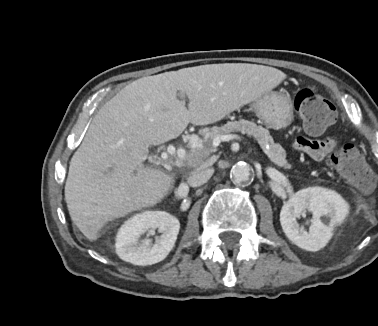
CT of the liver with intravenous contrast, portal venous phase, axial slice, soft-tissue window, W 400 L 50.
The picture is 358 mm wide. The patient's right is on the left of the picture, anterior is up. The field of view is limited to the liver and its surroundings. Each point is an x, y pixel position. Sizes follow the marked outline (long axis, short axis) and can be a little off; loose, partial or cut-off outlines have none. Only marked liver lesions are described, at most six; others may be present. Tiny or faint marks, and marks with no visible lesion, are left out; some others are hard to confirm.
Findings: There is a hypoattenuating focal lesion in the right liver lobe, measuring about 4 mm. At this size it is too small to characterize. Location on the image: (134, 172).
IMPRESSION: Hypoattenuating focal lesion, 4 mm, in the right liver lobe.